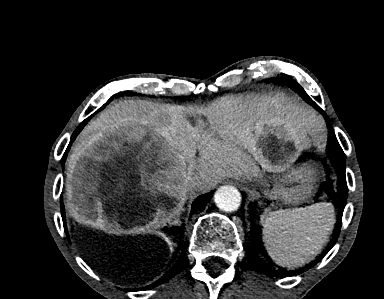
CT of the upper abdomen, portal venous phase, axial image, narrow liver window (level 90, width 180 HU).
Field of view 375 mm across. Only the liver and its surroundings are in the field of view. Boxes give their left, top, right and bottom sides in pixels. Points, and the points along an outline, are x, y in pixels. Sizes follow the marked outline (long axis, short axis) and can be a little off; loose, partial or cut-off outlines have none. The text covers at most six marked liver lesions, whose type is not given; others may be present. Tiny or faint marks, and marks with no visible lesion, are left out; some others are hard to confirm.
- Findings: Three marked liver lesions are seen on this slice. (1) 131 x 103 mm hypoattenuating mass lesion mainly in the right lobe, within left=73, top=113, right=186, bottom=232. (2) Poorly enhancing, hypoattenuating mass lesion in the left hepatic lobe, at (274, 143). (3) Hypoattenuating lesion, in the left lobe, at (195, 119).
- Appearance: Lesion 1 measures about 55 HU against about 100 HU in the liver around it. It enhances only in part, measuring from about 20 to 90 HU.
- Impression: Three liver lesions in both lobes, the largest 13.1 cm on this slice. All are hypoattenuating to the liver.